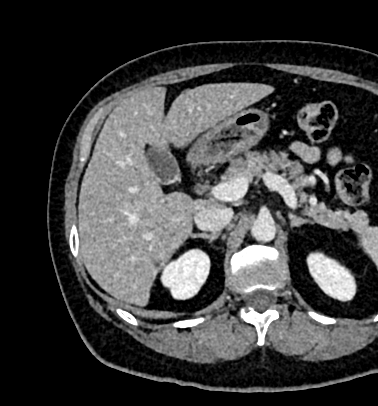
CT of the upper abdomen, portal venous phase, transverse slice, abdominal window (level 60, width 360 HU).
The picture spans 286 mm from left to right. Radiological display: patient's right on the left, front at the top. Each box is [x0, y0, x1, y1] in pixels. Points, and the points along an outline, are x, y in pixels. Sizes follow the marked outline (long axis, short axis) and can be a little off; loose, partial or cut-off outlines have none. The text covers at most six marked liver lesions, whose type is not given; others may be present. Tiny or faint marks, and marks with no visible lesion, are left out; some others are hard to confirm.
- Findings: A hypoattenuating lesion is seen in the right lobe, posteriorly. It is larger on the slices above.
- Position: It lies at (156, 263).
- Impression: Hypoattenuating lesion in the right lobe on this slice.